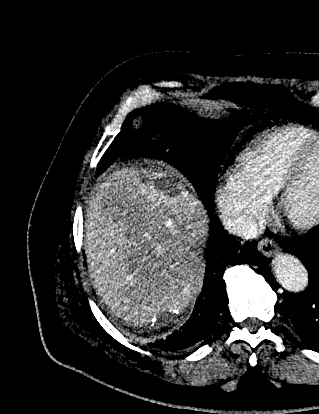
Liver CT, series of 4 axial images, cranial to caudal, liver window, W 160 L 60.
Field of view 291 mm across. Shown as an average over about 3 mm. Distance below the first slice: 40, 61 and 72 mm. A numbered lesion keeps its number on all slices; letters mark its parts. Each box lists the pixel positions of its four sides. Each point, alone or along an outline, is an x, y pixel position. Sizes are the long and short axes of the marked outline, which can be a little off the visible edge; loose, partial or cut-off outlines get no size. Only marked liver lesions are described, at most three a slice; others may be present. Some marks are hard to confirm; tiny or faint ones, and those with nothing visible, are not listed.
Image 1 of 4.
(1) Hypoattenuating lesion mainly in the right lobe. This slice passes near its upper end. Its attenuation is about 35 HU; the adjacent liver is about 70 HU. It lies at (169, 185).
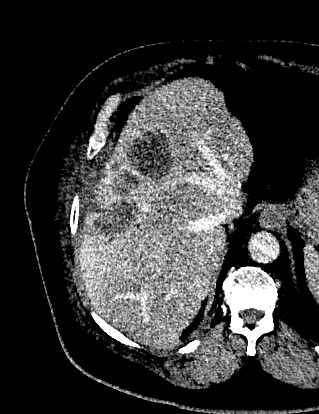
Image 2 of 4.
(1) Hypoattenuating mass lesion mostly in the right hepatic lobe, about 10.7 x 4.4 cm overall. It is hypoattenuating to the liver parenchyma by about 40 HU (35 versus 75 HU). Its outline is notched, as when neighboring lesions touch. Its outline runs through (146, 132) (157, 132) (166, 137) (173, 166) (159, 179) (141, 176) (125, 196) (135, 204) (135, 220) (123, 232) (104, 234) (95, 227) (94, 221) (103, 209) (121, 198) (112, 188) (111, 167) (115, 165) (137, 175) (128, 152) (133, 140).
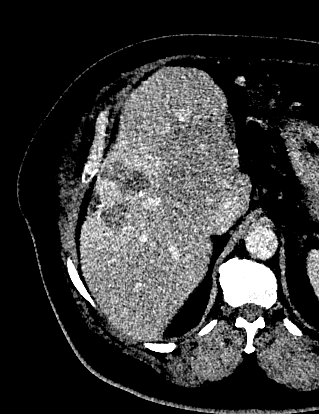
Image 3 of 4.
There are three marked areas on this slice; they are parts of two liver lesions. (1a) Hypoattenuating part, 4.5 x 2.5 cm, in the right liver lobe, within left=100, top=162, right=148, bottom=195. (1b) 2.7 x 2.5 cm round hypoattenuating part in the right lobe, within left=100, top=202, right=127, bottom=228. (2) Hypoattenuating focal lesion, in the right hepatic lobe, at (94, 206). Part 1a measures about 45 HU against about 85 HU in the liver around it.
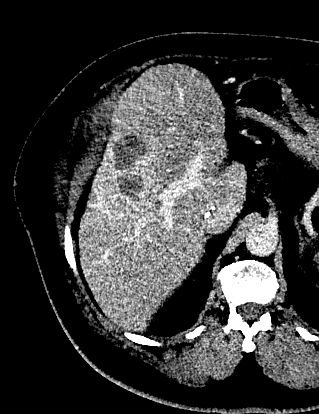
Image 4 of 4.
One marked liver lesion appears as two separate parts on this slice. (1a) Hypoattenuating part, 3.3 x 2.5 cm, in the right hepatic lobe, within left=113, top=136, right=144, bottom=168. (1b) Round hypoattenuating part, 2.3 x 1.9 cm, in the right liver lobe, within left=119, top=176, right=142, bottom=195. Part 1a is hypoattenuating to the liver parenchyma by about 45 HU (35 versus 80 HU).
Summary: Marked liver lesions in the right lobe, with areas that join one another between slices.